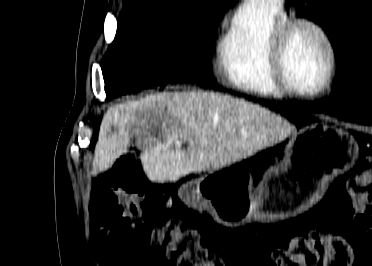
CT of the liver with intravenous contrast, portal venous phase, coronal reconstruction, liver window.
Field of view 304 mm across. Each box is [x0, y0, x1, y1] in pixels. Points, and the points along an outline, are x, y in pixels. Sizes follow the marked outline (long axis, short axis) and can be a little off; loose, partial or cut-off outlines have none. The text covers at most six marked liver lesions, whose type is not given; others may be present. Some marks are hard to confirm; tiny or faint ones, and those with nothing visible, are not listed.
On this image: Two focal liver lesions are marked on this plane. (1) Hypoattenuating mass lesion, 4.5 x 3.3 cm, mostly in the right hepatic lobe, outline 150,107 167,107 172,115 178,119 179,125 178,128 172,132 170,137 167,138 166,143 157,143 156,146 152,147 152,149 141,149 140,146 135,146 134,143 130,143 125,126 126,122 129,121 136,110 149,110. (2) Hypoattenuating lesion, in the right liver lobe, at (110, 133). Lesion 1's attenuation is about 85 HU; the adjacent liver is about 115 HU.
Impression: Two liver lesions in the right lobe, the largest 4.5 cm on this plane.